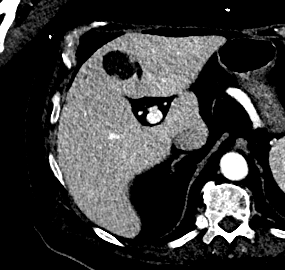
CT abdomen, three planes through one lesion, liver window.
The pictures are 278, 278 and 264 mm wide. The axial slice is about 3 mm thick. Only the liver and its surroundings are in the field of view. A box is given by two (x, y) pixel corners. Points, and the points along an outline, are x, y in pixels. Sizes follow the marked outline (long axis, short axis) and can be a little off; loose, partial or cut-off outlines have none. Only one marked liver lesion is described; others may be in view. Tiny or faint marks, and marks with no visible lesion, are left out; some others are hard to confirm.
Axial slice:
There is an ovoid hypoattenuating lesion mostly in the right hepatic lobe, measuring about 34 x 25 mm. Its margin is well defined. Position: (103, 51)-(134, 79).
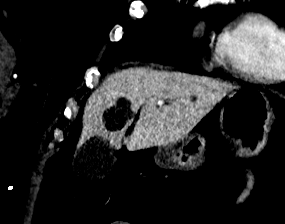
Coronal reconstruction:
36 x 25 mm. It lies within (103, 97)-(133, 130).
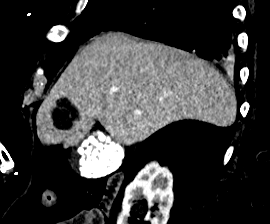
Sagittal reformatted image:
33 x 26 mm. Location on the image: (52, 97)-(78, 129).
Summary: The lesion is 3.1 x 2.8 x 3.4 cm in extent (transverse x anteroposterior x craniocaudal), about 12 mL.